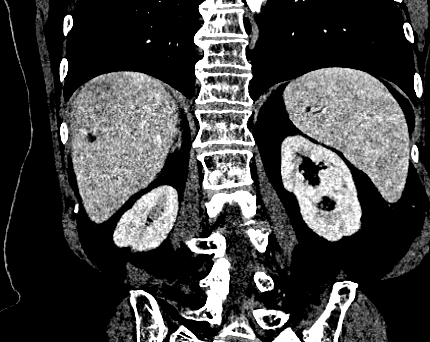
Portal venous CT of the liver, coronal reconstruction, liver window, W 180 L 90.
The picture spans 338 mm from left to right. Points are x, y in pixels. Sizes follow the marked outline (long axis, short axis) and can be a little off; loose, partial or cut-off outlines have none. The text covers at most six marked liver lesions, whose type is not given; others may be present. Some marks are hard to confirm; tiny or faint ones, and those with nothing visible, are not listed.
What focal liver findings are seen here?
A hypoattenuating lesion is seen in the right liver lobe; it measures about 8 mm on this plane. At this size it is too small to characterize.
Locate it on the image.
Position: (91, 137).